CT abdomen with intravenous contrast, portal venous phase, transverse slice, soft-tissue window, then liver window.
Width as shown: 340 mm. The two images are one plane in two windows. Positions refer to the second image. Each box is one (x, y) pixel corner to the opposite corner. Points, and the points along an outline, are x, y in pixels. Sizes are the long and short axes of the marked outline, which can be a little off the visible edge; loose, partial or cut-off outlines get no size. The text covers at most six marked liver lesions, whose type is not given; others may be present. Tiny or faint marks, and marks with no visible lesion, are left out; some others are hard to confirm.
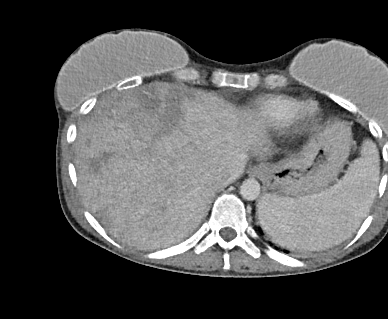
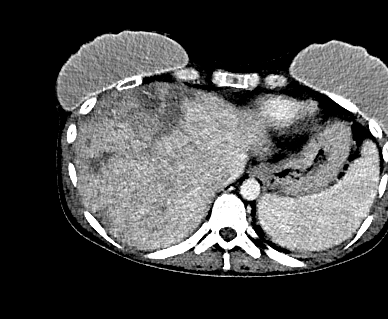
On this image: There are at least three marked areas on this slice; they are parts of at least two liver lesions. (1a) Large hypoattenuating part in the liver, at (158, 110). (1b) Poorly enhancing, hypoattenuating part, 21 x 14 mm, in the right hepatic lobe, outline 104,153 106,153 108,157 102,163 99,171 97,172 91,171 88,166 88,160 90,158 98,157. (2) Hypoattenuating lesion, 5 mm, in the right hepatic lobe, within (87, 139) to (90, 144). Lesion 2 is too small to characterize. Part 1a's attenuation is about 60 HU; the adjacent liver is about 85 HU.
Impression: Multiple liver lesions. All are hypoattenuating to the liver.